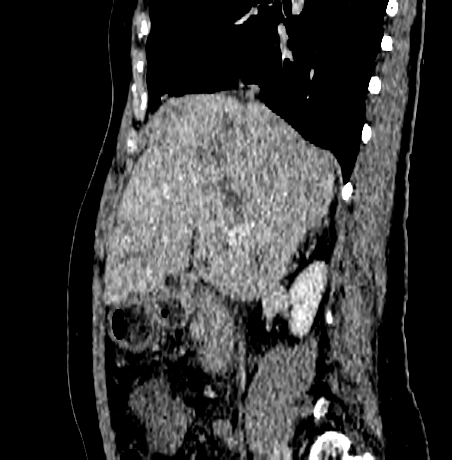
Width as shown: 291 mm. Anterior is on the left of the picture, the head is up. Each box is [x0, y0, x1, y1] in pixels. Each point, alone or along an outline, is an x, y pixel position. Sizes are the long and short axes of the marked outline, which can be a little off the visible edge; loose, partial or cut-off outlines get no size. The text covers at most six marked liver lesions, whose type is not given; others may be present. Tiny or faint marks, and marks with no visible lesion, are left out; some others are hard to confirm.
Portal venous abdominal CT, sagittal reconstruction, liver window.
Findings: There are at least four marked areas on this plane; they are parts of at least two liver lesions. (1a) Hypoattenuating part, in the liver, at (234, 198). Only its margin lies in this plane. (1b) Hypoattenuating part in the liver, at (215, 153). This plane passes near its edge. (2) Hypoattenuating focal lesion in the liver, at (256, 267). (1c) Hypoattenuating part, in the liver, at (227, 125). This plane passes near its edge. Part 1a measures about 55 HU against about 90 HU in the liver around it. It is partially enhancing, ranging from about 30 to 90 HU. It may consist of adjoining lesions.
IMPRESSION: Multiple liver lesions. All are hypoattenuating to the liver.